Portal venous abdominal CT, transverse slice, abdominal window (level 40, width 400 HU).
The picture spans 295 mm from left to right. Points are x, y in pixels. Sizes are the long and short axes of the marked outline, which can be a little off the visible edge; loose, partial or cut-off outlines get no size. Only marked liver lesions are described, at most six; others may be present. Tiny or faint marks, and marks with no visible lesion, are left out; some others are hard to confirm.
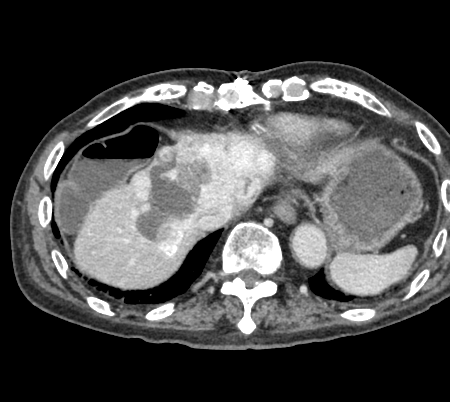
FINDINGS: There is a large lesion with heterogeneous contrast enhancement in the liver. It enhances only in part, measuring from about 25 to 205 HU. Position: (184, 185).
IMPRESSION: Large lesion with heterogeneous contrast enhancement in the liver.